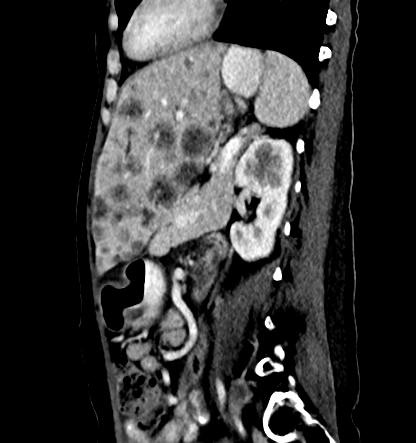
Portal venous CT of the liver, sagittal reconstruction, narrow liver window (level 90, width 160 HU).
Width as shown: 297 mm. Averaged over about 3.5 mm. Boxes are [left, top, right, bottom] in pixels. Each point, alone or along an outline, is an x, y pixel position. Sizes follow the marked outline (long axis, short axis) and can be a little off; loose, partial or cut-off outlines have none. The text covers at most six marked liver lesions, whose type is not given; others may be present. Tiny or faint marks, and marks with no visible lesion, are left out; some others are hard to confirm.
On this image: This plane shows at least five marked areas, which belong to at least two liver lesions. (1a) Large hypoattenuating part, mainly in the left lobe, at (123, 218). (1b) Lobulated hypoattenuating part in the liver, 50 by 30 mm overall, outline 211,119 214,119 216,124 211,130 211,146 204,156 189,158 183,156 179,151 178,160 176,163 170,163 167,160 165,152 157,149 150,143 149,133 159,123 168,123 176,135 179,136 187,126 206,126. (1c) Lobulated hypoattenuating part in the left hepatic lobe, 28 by 19 mm overall, outline 131,85 135,85 136,87 134,96 141,102 143,112 135,121 127,122 119,117 117,114 117,109 118,106 131,93. (1d) Hypoattenuating part, 6 mm, in the left lobe, outline 103,246 107,246 108,251 103,252 101,249. (2) Hypoattenuating lesion, in the left hepatic lobe, at (187, 61). Part 1a's attenuation is about 85 HU; the adjacent liver is about 110 HU. It enhances unevenly, from about 45 to 115 HU. Its outline is notched, as when neighboring lesions touch.
Impression: Multiple liver lesions. All are hypoattenuating to the liver.